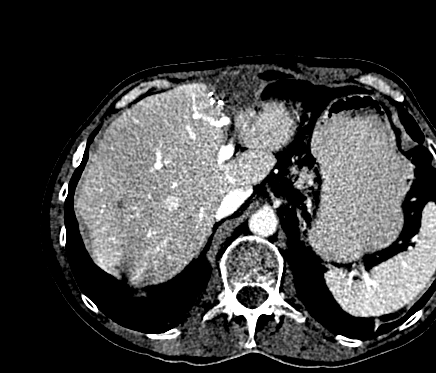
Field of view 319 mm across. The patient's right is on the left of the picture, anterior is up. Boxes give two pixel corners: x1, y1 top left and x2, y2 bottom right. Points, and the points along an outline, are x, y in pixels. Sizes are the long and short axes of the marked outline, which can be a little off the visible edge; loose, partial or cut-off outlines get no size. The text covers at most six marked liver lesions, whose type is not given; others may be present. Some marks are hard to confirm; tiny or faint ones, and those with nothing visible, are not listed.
Abdominal CT with intravenous contrast, portal venous phase, axial image, narrow liver window (level 80, width 150 HU).
Description: Hypoattenuating lesion in the right lobe, about 4 mm. At this size it is too small to characterize. Position: x1=118 y1=202 x2=122 y2=206.
Summary: Hypoattenuating lesion in the right lobe, 4 mm on this slice.